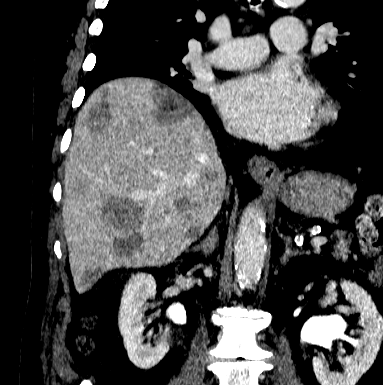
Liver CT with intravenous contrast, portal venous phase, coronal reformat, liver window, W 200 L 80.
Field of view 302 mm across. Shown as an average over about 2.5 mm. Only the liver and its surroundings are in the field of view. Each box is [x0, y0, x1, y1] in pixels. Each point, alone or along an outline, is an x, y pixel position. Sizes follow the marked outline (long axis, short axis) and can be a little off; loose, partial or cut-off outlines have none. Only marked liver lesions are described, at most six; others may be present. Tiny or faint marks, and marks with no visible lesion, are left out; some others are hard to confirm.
FINDINGS: This plane shows at least seven marked areas, which belong to at least four liver lesions. (1a) 5.2 x 3.4 cm hypoattenuating part in the right hepatic lobe, within [100, 196, 143, 258]. (2a) 3.8 x 2.8 cm oval hypoattenuating, poorly enhancing part in the right liver lobe, within [151, 82, 193, 124]. (2b) Ovoid hypoattenuating part, 2.7 x 1.9 cm, in the right lobe, within [88, 100, 110, 132]. (1b) Hypoattenuating part, in the right liver lobe, at (184, 204). (3) Oval hypoattenuating, poorly enhancing lesion, 2.0 x 1.2 cm, in the right liver lobe, subcapsular, within [81, 267, 101, 287]. (1c) Rounded hypoattenuating, poorly enhancing part, 1.1 x 0.9 cm, in the right hepatic lobe, within [187, 227, 199, 237]. Part 1a measures about 60 HU against about 100 HU in the liver around it.
Impression: Multiple liver lesions, up to 5.2 cm here. All are hypoattenuating to the liver.